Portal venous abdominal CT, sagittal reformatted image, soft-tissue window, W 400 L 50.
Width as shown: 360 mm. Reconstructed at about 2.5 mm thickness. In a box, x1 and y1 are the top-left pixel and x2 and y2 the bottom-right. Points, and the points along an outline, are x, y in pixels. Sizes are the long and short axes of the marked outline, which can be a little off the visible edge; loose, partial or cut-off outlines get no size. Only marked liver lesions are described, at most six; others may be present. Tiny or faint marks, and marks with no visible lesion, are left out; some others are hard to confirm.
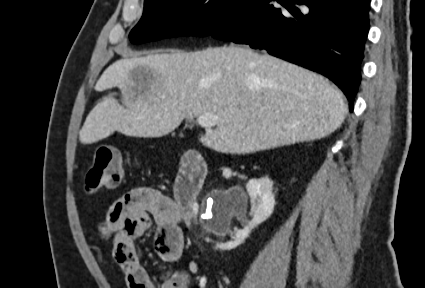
A hypoattenuating, poorly enhancing mass lesion is seen in the liver; it measures about 36 by 28 mm on this plane. Its attenuation is about 55 HU; the adjacent liver is about 110 HU. Its outline runs through 138,65 146,65 153,68 160,76 159,78 160,85 157,88 155,95 147,102 131,103 129,102 126,93 128,74 133,67.